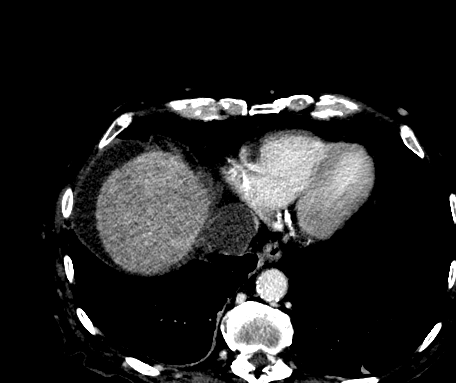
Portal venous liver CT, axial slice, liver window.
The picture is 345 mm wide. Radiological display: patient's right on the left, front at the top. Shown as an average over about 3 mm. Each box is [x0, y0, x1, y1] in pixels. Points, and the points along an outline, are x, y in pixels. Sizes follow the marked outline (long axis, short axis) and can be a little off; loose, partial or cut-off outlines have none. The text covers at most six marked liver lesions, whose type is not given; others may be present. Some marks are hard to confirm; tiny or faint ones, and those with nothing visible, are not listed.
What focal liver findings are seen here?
This slice shows an oval poorly enhancing, hypoattenuating mass in the liver, abutting the liver capsule, about 4.2 x 3.0 cm.
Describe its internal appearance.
It is hypoattenuating to the liver parenchyma by about 55 HU (45 versus 100 HU).
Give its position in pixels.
Outline: 229,204 239,204 243,206 250,216 251,225 242,243 233,251 223,253 218,250 210,249 205,245 203,241 203,231 208,221 220,209.